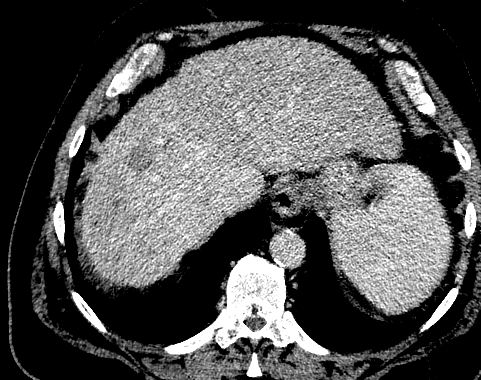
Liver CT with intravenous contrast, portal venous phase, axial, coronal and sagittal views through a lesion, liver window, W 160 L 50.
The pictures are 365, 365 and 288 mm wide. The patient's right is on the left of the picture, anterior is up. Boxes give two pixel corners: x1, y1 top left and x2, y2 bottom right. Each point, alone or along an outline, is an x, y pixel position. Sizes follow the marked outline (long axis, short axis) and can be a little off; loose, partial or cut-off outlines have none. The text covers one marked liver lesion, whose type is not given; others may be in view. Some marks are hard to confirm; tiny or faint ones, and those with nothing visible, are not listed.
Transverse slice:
Rounded hypoattenuating focal lesion mainly in the right lobe, about 22 x 19 mm. Its attenuation is about 55 HU; the adjacent liver is about 75 HU. It lies within x1=125 y1=147 x2=152 y2=171.
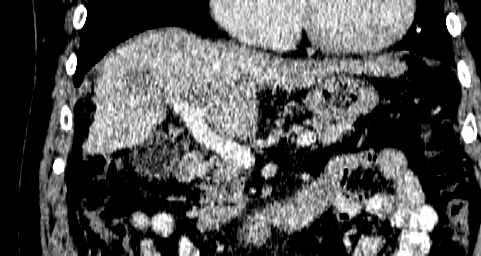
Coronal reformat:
22 x 20 mm. It lies within x1=125 y1=66 x2=152 y2=91.
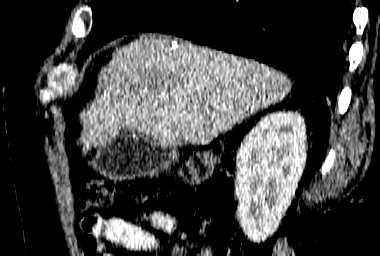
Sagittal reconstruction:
It lies at (159, 79).
Conclusion: Rounded hypoattenuating focal lesion mainly in the right lobe.